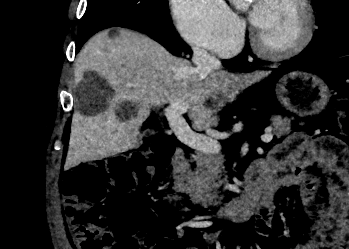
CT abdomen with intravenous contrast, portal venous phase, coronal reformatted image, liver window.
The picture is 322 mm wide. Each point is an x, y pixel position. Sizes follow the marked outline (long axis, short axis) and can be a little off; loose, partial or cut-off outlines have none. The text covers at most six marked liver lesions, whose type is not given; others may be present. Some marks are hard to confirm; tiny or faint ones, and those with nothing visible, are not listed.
There are four marked areas on this plane; they are parts of three liver lesions. (1a) Round hypoattenuating, poorly enhancing part, 42 x 38 mm, in the right hepatic lobe, at (93, 94). (1b) 22 x 18 mm hypoattenuating, poorly enhancing part in the right hepatic lobe, at (126, 110). (2) Hypoattenuating, poorly enhancing focal lesion, in the liver, at (211, 102). (3) Hypoattenuating focal lesion, 9 mm, in the right lobe, subcapsular, at (113, 33). Part 1a measures about 50 HU against about 110 HU in the liver around it. Its margin is well defined.